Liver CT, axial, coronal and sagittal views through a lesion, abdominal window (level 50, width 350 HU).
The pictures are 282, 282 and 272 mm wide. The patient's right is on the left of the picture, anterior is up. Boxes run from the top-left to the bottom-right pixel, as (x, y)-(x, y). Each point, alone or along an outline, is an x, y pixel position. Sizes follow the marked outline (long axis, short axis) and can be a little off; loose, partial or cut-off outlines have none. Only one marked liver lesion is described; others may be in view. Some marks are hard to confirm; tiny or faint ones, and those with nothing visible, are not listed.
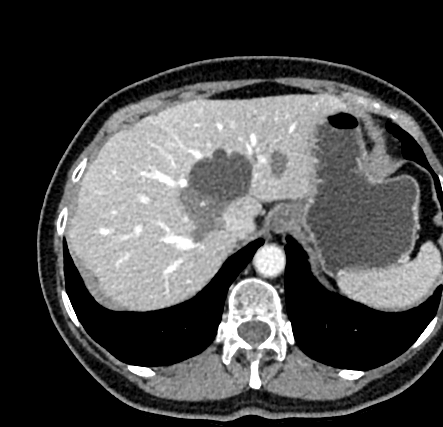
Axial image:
There is a hypoattenuating lesion in the liver, measuring about 61 by 38 mm. Its attenuation is about 20 HU; the adjacent liver is about 130 HU. Its attenuation is heterogeneous, from about -5 to 70 HU. It is well defined. Its bounding box is (182, 149)-(251, 239).
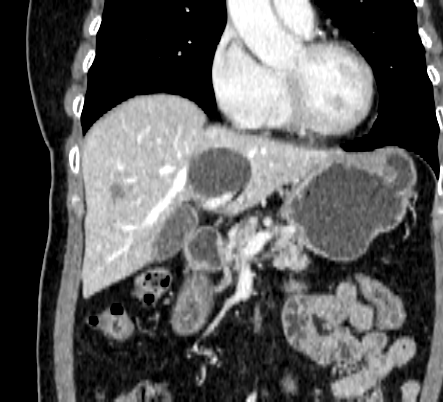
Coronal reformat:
41 by 31 mm. Location on the image: (188, 148)-(250, 197).
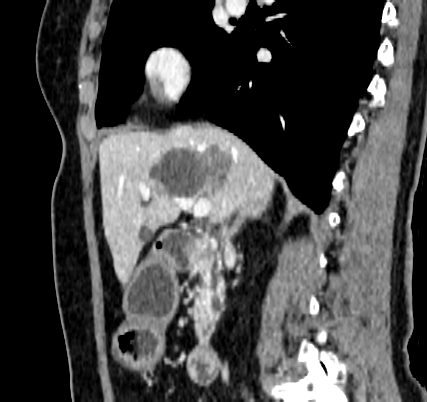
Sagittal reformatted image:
53 by 32 mm. Location on the image: (150, 144)-(232, 197).
Impression: The lesion is 4.5 x 5.9 x 3.4 cm in extent (transverse x anteroposterior x craniocaudal), about 34 mL.